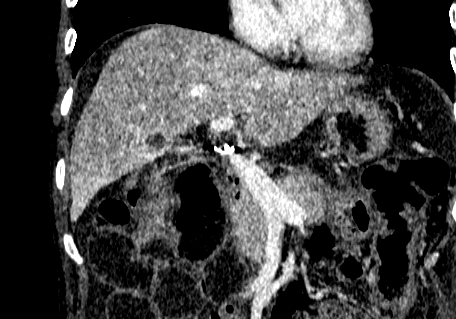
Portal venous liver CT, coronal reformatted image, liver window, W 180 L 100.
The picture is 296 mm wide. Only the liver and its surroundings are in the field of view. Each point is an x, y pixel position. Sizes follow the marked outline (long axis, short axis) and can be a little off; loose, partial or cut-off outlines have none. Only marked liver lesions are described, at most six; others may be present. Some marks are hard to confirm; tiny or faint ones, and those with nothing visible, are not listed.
- Findings: There is a rounded hypoattenuating, poorly enhancing focal lesion in the right liver lobe, measuring about 1.2 x 1.0 cm.
- Appearance: Its attenuation is about 60 HU; the adjacent liver is about 115 HU. It is well circumscribed.
- Position: It lies at (155, 141).
- Impression: Rounded hypoattenuating, poorly enhancing focal lesion in the right liver lobe, 1.2 cm on this plane.